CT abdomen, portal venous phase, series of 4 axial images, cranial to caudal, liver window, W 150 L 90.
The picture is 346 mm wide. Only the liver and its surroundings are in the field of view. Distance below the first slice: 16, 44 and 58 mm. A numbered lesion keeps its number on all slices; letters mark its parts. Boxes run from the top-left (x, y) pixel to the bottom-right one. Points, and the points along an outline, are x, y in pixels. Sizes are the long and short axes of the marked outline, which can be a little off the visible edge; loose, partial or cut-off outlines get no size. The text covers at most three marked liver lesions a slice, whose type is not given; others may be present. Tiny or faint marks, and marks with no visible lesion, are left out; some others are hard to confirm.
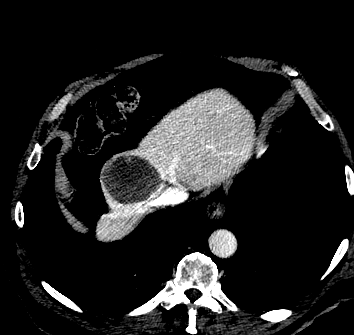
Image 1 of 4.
(1) This slice shows a poorly enhancing, hypoattenuating lesion in the liver, about 59 by 48 mm. Its attenuation is about 45 HU; the adjacent liver is about 125 HU. Position: (101, 155) to (160, 204).
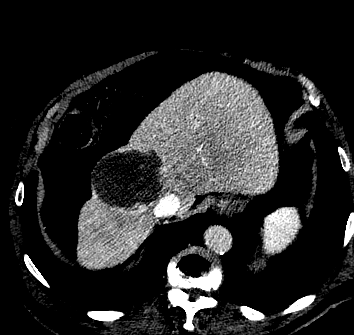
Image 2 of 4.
(1) A hypoattenuating focal lesion is seen in the liver, abutting the liver capsule; it measures about 72 by 57 mm on this slice. It measures about 20 HU against about 95 HU in the liver around it. Its bounding box is (92, 150) to (161, 207).
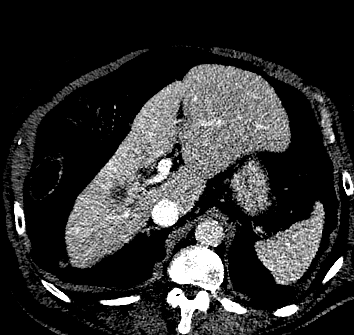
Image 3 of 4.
(1) There is a rounded poorly enhancing, hypoattenuating lesion in the liver. It is larger on the slices above. It measures about 50 HU against about 100 HU in the liver around it. Location on the image: (119, 193).
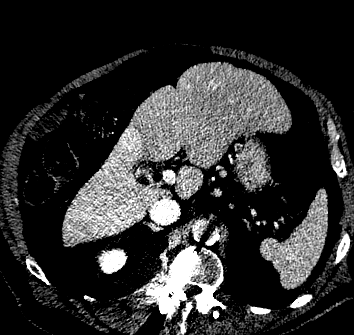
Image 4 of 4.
No liver lesion is outlined on this slice. The liver measures about 100 HU.
Impression: The scan holds one marked liver lesion. It has a longest axial diameter of 73 mm over all slices, spans 64 mm from top to bottom and holds about 120 mL.